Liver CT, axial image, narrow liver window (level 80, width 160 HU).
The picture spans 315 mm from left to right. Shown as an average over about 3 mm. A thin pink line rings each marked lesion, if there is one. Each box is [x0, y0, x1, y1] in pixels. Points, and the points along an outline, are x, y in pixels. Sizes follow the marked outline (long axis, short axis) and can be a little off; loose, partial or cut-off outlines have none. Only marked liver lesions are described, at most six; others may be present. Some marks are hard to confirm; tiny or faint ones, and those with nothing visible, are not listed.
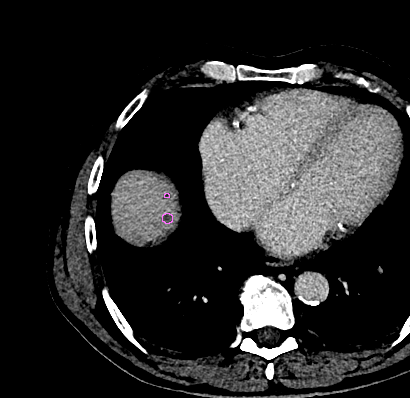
Description: Two marked liver lesions are seen on this slice. (1) 7 mm hypoattenuating lesion in the right hepatic lobe, at (167, 218). (2) Hypoattenuating focal lesion, 3 mm, in the right liver lobe, at (166, 195). Both are too small to characterize.
Summary: Two liver lesions in the right lobe, the largest 7 mm on this slice.